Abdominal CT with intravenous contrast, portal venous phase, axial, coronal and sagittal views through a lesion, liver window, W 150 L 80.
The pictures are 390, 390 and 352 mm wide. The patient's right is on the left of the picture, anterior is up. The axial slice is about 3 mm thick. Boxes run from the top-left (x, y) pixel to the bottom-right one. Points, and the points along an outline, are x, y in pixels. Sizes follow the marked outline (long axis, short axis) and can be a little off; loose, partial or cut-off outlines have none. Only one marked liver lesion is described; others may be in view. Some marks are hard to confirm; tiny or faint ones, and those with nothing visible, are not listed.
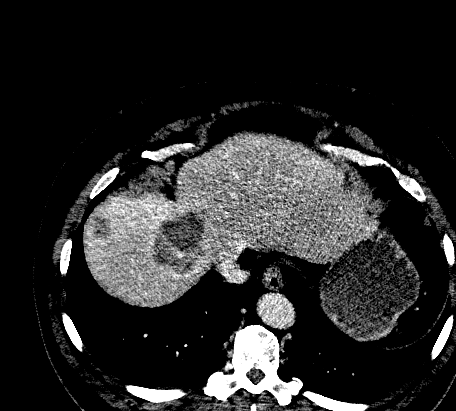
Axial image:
There is a poorly enhancing, hypoattenuating mass lesion in the liver, measuring about 5.4 x 4.2 cm. Its attenuation is about 50 HU; the adjacent liver is about 95 HU. Its edge follows 189,212 196,214 202,220 203,231 199,242 201,253 195,257 193,265 189,270 177,271 167,265 160,264 155,261 154,245 160,233 160,227 163,222 172,220 179,215.
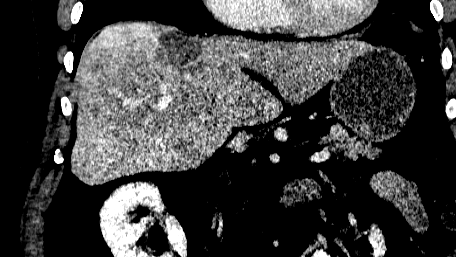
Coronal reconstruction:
4.5 x 3.6 cm. Outline: 166,28 175,28 182,30 183,32 195,37 196,39 200,41 201,53 199,56 199,67 197,69 181,70 177,67 172,66 171,64 163,63 156,59 157,49 159,47 159,37 163,30.
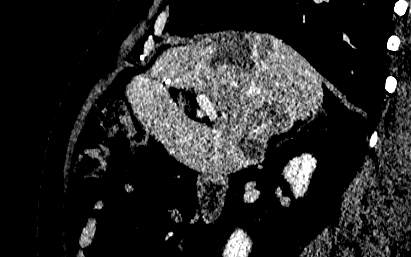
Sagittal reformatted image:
5.7 x 4.0 cm. Outline: 227,30 239,30 240,32 253,35 266,35 270,37 271,40 271,52 264,59 257,60 254,67 249,71 237,70 233,67 226,66 225,64 215,69 212,68 210,66 210,60 215,49 216,37 220,33 226,32.
Impression: The lesion is 4.3 x 5.6 x 3.9 cm in extent (transverse x anteroposterior x craniocaudal), about 41 mL.